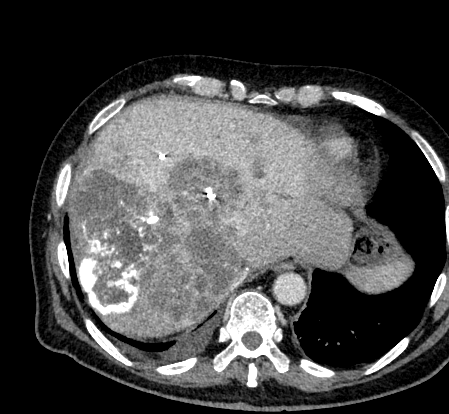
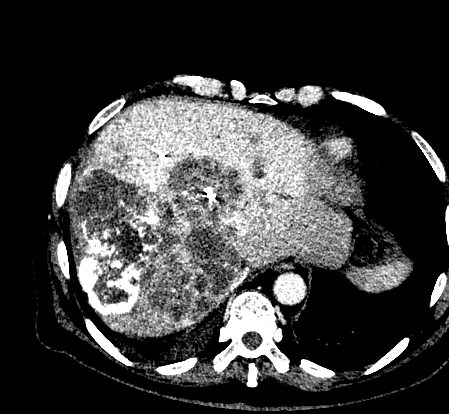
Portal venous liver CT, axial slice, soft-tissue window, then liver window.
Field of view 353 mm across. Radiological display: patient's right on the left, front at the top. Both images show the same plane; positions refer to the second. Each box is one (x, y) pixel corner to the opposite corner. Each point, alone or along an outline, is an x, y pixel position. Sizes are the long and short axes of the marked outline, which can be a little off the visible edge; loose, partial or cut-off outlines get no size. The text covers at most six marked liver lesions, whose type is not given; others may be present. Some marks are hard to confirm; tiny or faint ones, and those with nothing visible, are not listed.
One marked liver lesion appears as at least four separate parts on this slice. (1a) 15.4 x 14.3 cm heterogeneous part in the liver, within (70, 157) to (242, 335). (1b) 2.0 x 1.3 cm ovoid hypoattenuating part in the left liver lobe, within (250, 154) to (267, 179). (1c) Hypoattenuating part in the right hepatic lobe, at (118, 160). (1d) 0.7 cm hypoattenuating part in the left hepatic lobe, within (251, 135) to (259, 142). Part 1a is heterogeneous, ranging from about 35 to 215 HU. It contains markedly hyperattenuating material (over 500 HU) at (86, 271).